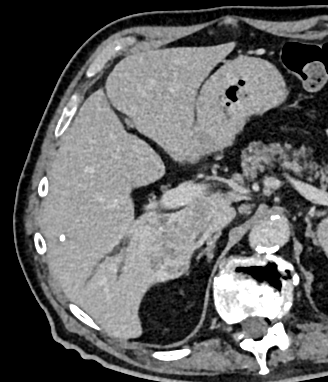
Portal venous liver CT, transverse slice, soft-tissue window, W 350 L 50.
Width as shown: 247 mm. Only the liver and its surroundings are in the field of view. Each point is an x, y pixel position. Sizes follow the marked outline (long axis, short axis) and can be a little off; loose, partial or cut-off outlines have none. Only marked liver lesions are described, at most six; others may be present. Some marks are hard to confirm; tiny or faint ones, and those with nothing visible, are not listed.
Findings: This slice shows three marked areas that join into one lesion outside it. (1a) Hypoattenuating part in the right lobe, at (170, 240). (1b) 23 by 17 mm oval hypoattenuating part in the liver, at (199, 219). (1c) Hypoattenuating part in the right hepatic lobe, toward the back, at (170, 269). Part 1a measures about 90 HU against about 110 HU in the liver around it.